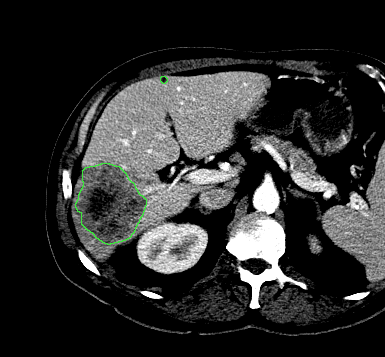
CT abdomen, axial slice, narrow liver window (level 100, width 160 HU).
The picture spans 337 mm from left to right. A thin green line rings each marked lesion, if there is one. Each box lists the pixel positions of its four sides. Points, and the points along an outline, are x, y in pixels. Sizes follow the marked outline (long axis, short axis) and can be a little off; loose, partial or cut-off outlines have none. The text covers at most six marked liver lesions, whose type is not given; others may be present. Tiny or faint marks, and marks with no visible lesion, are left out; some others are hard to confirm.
- Findings: This slice shows two marked liver lesions. (1) Hypoattenuating lesion, 71 x 56 mm, in the right hepatic lobe, at (111, 207). (2) Hypoattenuating lesion, 5 mm, in the liver, at (163, 79). Lesion 2 is too small to characterize.
- Appearance: Lesion 1 measures about 65 HU against about 105 HU in the liver around it. Its attenuation is heterogeneous, from about 25 to 90 HU.
- Impression: Two liver lesions, the largest 7.1 cm on this slice.